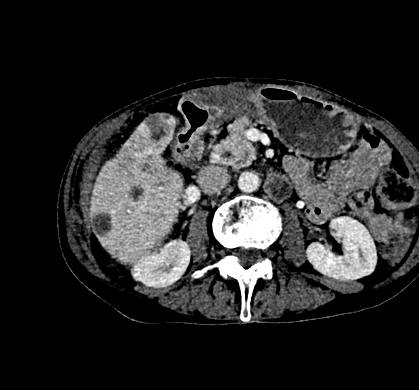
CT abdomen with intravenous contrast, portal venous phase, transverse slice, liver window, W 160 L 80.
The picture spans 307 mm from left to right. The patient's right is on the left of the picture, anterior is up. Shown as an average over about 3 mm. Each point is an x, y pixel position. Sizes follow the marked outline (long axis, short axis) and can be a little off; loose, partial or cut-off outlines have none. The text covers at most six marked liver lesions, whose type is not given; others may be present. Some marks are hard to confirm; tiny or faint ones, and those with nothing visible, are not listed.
This slice shows three marked liver lesions. (1) Hypoattenuating lesion in the liver, at (159, 130). It is larger on the slices above. (2) Rounded poorly enhancing, hypoattenuating focal lesion, in the right lobe, at (101, 223). It is larger on the slices above. (3) Rounded poorly enhancing, hypoattenuating lesion, 11 by 10 mm, in the right hepatic lobe, at (135, 193). Lesion 1's attenuation is about 60 HU; the adjacent liver is about 95 HU.